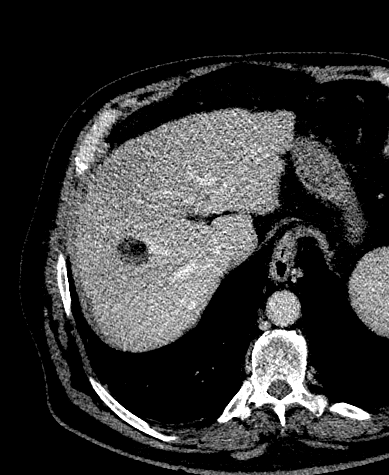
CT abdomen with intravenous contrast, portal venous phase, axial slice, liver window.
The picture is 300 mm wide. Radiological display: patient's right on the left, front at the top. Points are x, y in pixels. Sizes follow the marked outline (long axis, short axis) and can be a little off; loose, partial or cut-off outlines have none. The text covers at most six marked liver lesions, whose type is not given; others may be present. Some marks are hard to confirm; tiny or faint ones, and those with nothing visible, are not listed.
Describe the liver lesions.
There is a hypoattenuating lesion in the right hepatic lobe, measuring about 25 by 22 mm.
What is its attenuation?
It measures about 10 HU against about 75 HU in the liver around it. Its attenuation is heterogeneous.